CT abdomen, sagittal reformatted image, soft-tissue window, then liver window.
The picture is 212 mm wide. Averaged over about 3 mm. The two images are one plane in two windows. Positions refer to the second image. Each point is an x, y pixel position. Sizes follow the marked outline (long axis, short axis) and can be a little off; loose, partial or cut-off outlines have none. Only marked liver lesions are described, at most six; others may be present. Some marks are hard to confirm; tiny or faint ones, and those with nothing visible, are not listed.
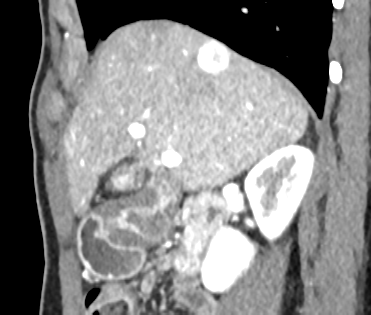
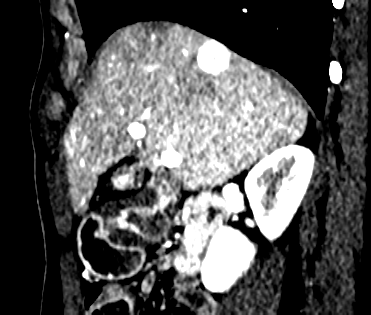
Findings: Markedly hyperattenuating focal lesion in the right hepatic lobe, subcapsular, about 21 by 20 mm.
IMPRESSION: Markedly hyperattenuating focal lesion in the right hepatic lobe, 2.1 cm on this plane.